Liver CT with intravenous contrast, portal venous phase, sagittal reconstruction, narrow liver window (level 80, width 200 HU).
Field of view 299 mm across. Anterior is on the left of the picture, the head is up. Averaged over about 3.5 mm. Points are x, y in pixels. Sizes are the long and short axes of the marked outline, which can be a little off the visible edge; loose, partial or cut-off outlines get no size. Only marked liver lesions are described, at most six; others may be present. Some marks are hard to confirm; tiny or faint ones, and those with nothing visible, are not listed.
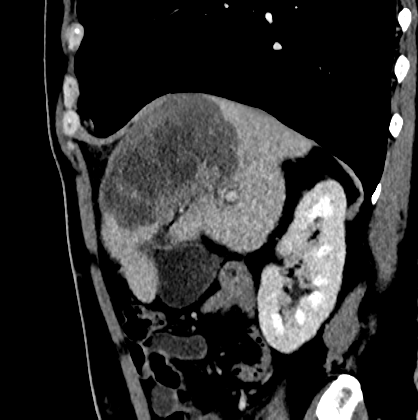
On this image: There is a poorly enhancing, hypoattenuating lesion mainly in the right lobe, subcapsular, measuring about 11.3 x 8.0 cm. Its attenuation is about 45 HU; the adjacent liver is about 95 HU.
Conclusion: Poorly enhancing, hypoattenuating lesion, 11.3 cm, mainly in the right lobe.